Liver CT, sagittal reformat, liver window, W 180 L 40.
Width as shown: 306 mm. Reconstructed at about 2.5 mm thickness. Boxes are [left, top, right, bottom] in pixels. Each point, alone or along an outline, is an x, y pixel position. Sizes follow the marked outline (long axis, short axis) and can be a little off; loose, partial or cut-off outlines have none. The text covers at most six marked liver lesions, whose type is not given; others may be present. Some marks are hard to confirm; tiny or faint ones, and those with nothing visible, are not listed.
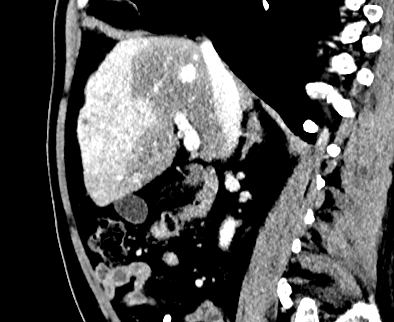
On this image: There is a lesion in the left lobe. Location on the image: (151, 68).
Summary: Lesion in the left lobe on this plane.